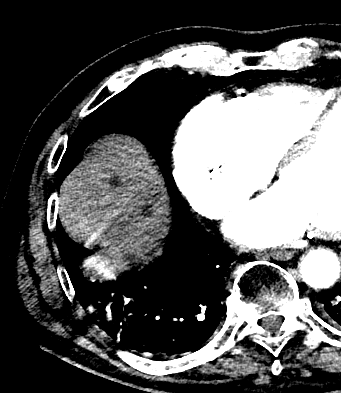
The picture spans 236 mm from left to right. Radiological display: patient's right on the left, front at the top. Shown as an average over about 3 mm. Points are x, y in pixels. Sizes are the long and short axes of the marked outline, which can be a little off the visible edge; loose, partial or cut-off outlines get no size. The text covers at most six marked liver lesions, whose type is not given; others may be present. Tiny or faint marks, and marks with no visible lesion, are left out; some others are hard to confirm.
Liver CT, axial slice, liver window.
- Findings: A hypoattenuating focal lesion is seen in the right lobe; it measures about 9 mm on this slice. At this size it is too small to characterize.
- Position: It lies at (114, 181).
- Impression: Hypoattenuating focal lesion in the right lobe, up to 9 mm here.